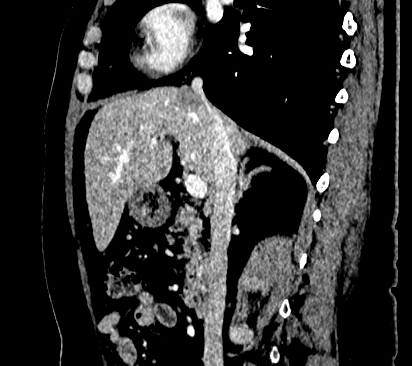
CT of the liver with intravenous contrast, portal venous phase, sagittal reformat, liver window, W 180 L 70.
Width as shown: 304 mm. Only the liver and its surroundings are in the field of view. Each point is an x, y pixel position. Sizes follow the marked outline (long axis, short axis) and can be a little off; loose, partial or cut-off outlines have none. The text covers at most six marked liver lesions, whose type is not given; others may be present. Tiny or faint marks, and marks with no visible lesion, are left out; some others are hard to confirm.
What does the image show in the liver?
This plane shows a rounded hypoattenuating lesion in the liver, about 1.9 x 1.6 cm.
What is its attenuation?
It is hypoattenuating to the liver parenchyma by about 25 HU (75 versus 100 HU).
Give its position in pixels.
It lies at (187, 100).